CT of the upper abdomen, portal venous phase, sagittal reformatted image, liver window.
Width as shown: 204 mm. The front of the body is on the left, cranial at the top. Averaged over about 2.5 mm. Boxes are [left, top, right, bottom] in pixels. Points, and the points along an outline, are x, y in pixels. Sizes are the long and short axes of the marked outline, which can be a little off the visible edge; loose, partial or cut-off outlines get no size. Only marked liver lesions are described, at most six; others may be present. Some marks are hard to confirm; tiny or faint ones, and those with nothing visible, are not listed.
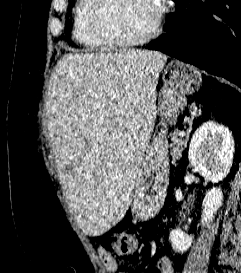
- Findings: This plane shows a hypoattenuating lesion in the liver.
- Position: (67, 169).
- Impression: Hypoattenuating lesion in the liver on this plane.